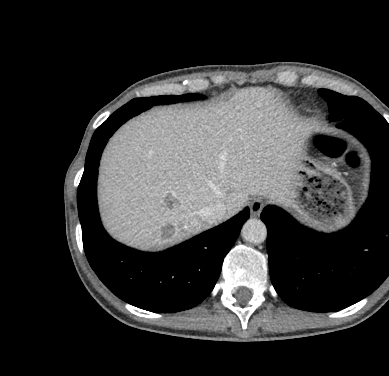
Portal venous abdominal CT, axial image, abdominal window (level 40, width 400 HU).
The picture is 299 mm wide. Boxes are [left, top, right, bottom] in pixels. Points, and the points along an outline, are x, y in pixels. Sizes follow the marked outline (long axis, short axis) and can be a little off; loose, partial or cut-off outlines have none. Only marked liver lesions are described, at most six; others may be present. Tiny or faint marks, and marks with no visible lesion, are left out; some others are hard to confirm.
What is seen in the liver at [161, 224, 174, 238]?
Poorly enhancing, hypoattenuating lesion in the right lobe, about 12 x 10 mm. It measures about 45 HU against about 105 HU in the liver around it. It is well defined.
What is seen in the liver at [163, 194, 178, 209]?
Rounded poorly enhancing, hypoattenuating lesion in the right liver lobe, about 12 x 11 mm. Its attenuation is about 55 HU; the adjacent liver is about 110 HU.